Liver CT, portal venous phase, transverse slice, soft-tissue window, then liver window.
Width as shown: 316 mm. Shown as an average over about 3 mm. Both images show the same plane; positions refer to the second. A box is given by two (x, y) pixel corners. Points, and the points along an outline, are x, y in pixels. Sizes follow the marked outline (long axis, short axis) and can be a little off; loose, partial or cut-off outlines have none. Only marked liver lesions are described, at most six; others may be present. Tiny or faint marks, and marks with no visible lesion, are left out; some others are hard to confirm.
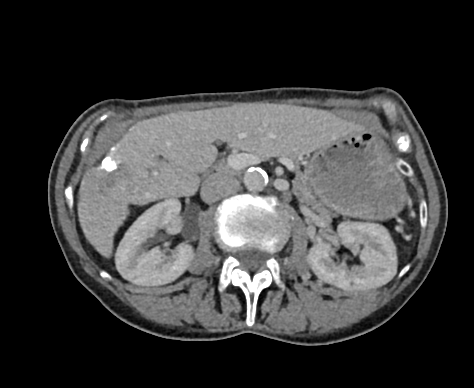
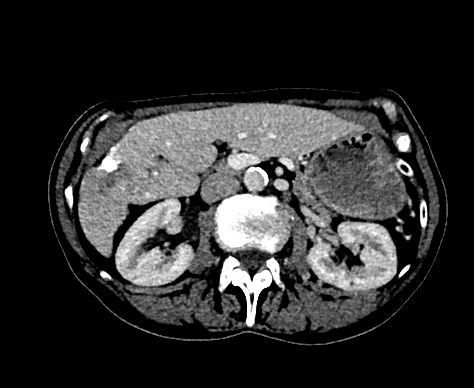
{"findings": "Heterogeneous lesion in the right hepatic lobe.", "appearance": "It contains markedly hyperattenuating material (over 500 HU) at (108, 164).", "position": "It lies at (114, 175).", "impression": "Heterogeneous lesion in the right hepatic lobe on this slice."}